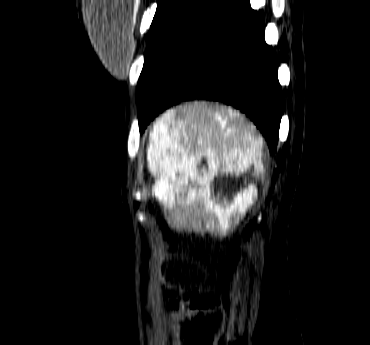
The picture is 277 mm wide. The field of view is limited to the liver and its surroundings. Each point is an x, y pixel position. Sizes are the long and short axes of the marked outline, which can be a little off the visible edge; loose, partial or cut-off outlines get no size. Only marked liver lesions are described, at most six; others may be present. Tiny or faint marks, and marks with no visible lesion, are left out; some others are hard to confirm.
Abdominal CT, sagittal reformat, narrow liver window (level 120, width 200 HU).
Findings: There are at least three marked areas on this plane; they are parts of at least two liver lesions. (1a) Hypoattenuating part in the right liver lobe, at (224, 188). (2) Hypoattenuating lesion, in the right lobe, at (180, 214). (1b) Hypoattenuating part in the right lobe, at (203, 166). Part 1a is hypoattenuating to the liver parenchyma by about 100 HU (65 versus 165 HU). It is heterogeneous, ranging from about 45 to 135 HU. It is well circumscribed.
IMPRESSION: Multiple liver lesions in the right lobe. All are hypoattenuating to the liver.